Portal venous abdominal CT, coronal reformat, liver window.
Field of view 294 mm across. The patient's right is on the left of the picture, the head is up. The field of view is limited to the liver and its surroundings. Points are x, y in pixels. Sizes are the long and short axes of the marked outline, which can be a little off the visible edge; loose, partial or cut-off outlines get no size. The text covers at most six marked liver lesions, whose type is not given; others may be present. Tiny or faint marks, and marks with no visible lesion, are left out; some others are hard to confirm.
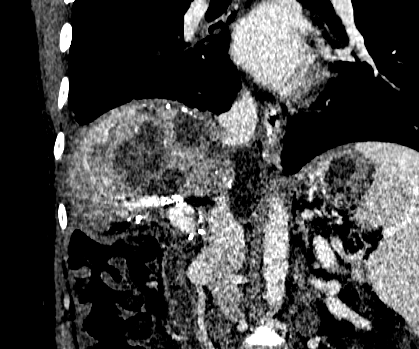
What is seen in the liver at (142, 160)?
Hypoattenuating lesion in the right lobe, about 6.8 x 4.4 cm overall. Its attenuation is about 45 HU; the adjacent liver is about 95 HU. It enhances only in part, measuring from about 20 to 80 HU. Its outline is notched, as when neighboring lesions touch.
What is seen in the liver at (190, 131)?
Round poorly enhancing, hypoattenuating mass lesion mainly in the right lobe, about 3.0 x 2.7 cm. It measures about 40 HU against about 90 HU in the liver around it.